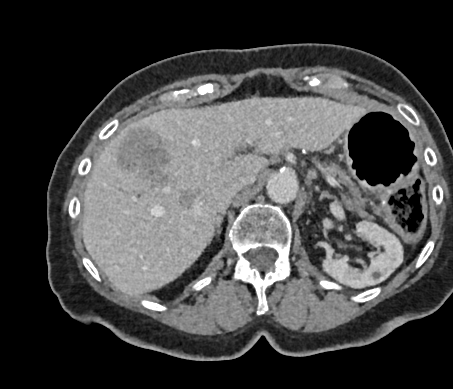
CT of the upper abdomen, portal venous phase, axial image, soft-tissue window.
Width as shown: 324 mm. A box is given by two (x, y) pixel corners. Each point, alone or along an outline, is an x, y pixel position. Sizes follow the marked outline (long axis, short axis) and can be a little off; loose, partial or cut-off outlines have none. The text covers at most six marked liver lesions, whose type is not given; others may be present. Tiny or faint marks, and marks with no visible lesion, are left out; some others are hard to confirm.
- Findings: Two marked liver lesions are seen on this slice. (1) 46 x 37 mm hypoattenuating lesion in the right hepatic lobe, outline (136, 127) (144, 127) (151, 130) (167, 144) (169, 153) (169, 161) (165, 167) (167, 180) (162, 184) (151, 185) (139, 178) (134, 172) (121, 168) (117, 163) (116, 149) (120, 141) (130, 129). (2) Hypoattenuating focal lesion in the right lobe, at (188, 197). This slice passes near its lower end.
- Appearance: Lesion 1's attenuation is about 65 HU; the adjacent liver is about 110 HU.
- Impression: Two liver lesions in the right lobe, the largest 4.6 cm on this slice.